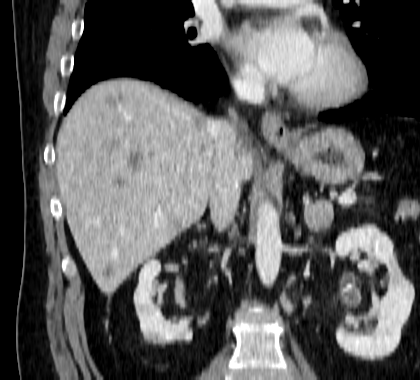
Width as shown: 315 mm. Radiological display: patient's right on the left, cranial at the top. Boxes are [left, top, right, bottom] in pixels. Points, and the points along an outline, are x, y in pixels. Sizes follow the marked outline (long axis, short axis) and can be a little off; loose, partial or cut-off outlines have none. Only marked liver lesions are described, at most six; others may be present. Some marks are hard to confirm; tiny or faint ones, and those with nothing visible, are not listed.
Abdominal CT, portal venous phase, coronal reformatted image, abdominal window (level 50, width 350 HU).
Description: This plane shows six marked liver lesions. (1) 1.5 x 1.2 cm poorly enhancing, hypoattenuating lesion in the right hepatic lobe, outline 130,152 140,152 140,155 142,156 141,167 138,167 137,171 133,171 132,167 128,167 127,160. (2) Hypoattenuating focal lesion in the right hepatic lobe, at (175, 224). (3) Hypoattenuating lesion, 1.4 x 1.0 cm, in the right hepatic lobe, outline 119,92 121,92 121,95 124,96 122,103 115,103 114,107 110,107 110,104 106,103 106,96 118,96. (4) Rounded hypoattenuating lesion, 1.1 x 1.0 cm, in the right hepatic lobe, outline 115,176 125,176 126,183 124,184 124,187 115,187 115,184 113,183. (5) Hypoattenuating, poorly enhancing lesion, 1.1 x 0.8 cm, in the right liver lobe, outline 105,264 112,264 113,268 113,275 109,275 108,279 107,275 103,275 103,268 105,267. (6) Hypoattenuating focal lesion in the right hepatic lobe, at (113, 142). This plane passes near its edge. Lesion 1 is hypoattenuating to the liver parenchyma by about 65 HU (50 versus 115 HU).
IMPRESSION: Six liver lesions in the right lobe on this plane. All are hypoattenuating to the liver.